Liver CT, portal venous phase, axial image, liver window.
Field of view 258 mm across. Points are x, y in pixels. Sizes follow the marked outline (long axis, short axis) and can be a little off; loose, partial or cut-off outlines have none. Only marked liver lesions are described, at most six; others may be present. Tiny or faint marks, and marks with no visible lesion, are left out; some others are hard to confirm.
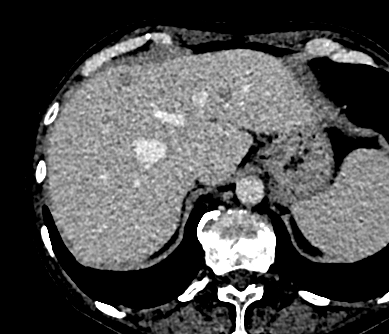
Findings: Two focal liver lesions are marked on this slice. (1) 9 mm hypoattenuating lesion in the liver, at (125, 79). (2) Hypoattenuating lesion in the left liver lobe, at (224, 94).
IMPRESSION: Two liver lesions on this slice.